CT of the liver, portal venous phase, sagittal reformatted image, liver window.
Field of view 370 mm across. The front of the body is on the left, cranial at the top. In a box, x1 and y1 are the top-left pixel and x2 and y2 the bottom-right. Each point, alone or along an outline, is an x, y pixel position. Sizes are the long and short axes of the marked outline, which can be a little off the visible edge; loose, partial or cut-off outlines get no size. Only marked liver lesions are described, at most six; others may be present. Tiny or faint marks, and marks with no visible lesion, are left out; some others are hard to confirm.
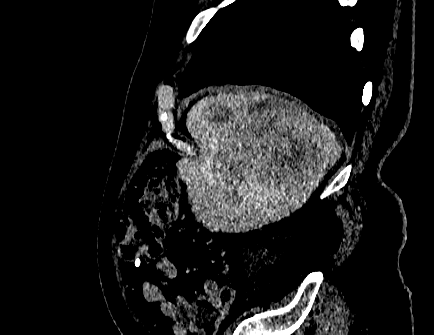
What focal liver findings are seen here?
There is a large hypoattenuating lesion in the right liver lobe.
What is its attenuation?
It is hypoattenuating to the liver parenchyma by about 20 HU (75 versus 95 HU). Its outline is notched, as when neighboring lesions touch.
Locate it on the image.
Location on the image: (287, 144).